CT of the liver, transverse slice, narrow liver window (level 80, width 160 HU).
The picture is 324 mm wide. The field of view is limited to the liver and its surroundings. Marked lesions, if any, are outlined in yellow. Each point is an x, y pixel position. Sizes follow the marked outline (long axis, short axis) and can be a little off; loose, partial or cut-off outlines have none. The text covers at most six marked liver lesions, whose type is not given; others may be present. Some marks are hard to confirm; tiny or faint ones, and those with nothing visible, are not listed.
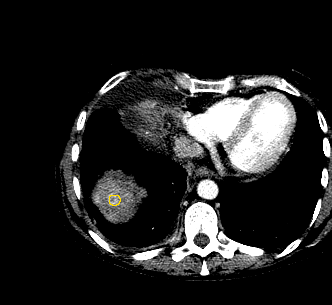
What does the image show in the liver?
This slice shows a round hyperattenuating lesion in the right hepatic lobe, posteriorly, about 1.0 x 0.9 cm.
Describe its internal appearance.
Its attenuation is about 100 HU; the adjacent liver is about 75 HU.